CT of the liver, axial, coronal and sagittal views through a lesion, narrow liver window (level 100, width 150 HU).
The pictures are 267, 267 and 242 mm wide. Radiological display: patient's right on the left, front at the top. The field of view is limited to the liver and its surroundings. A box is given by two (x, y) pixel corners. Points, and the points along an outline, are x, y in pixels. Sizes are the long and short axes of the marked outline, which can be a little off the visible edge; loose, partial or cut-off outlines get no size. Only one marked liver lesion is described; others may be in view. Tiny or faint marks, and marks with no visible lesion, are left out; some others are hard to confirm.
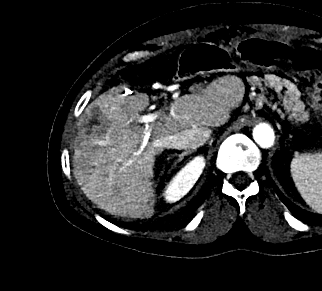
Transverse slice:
Round hypoattenuating focal lesion in the right hepatic lobe, about 2.6 x 2.4 cm. Its attenuation is about 80 HU; the adjacent liver is about 105 HU. It lies within (82, 107)-(109, 137).
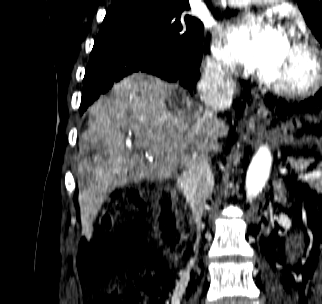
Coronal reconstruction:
Location on the image: (95, 154).
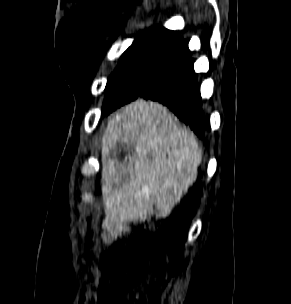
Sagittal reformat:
Position: (124, 154).
Impression: Round hypoattenuating focal lesion in the right hepatic lobe.